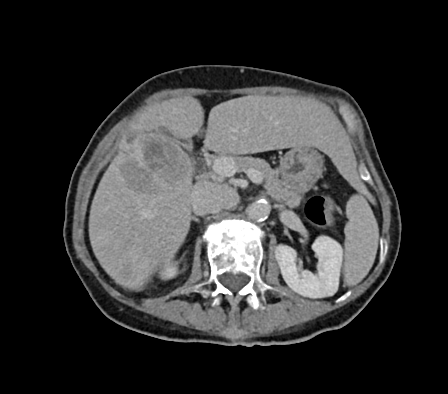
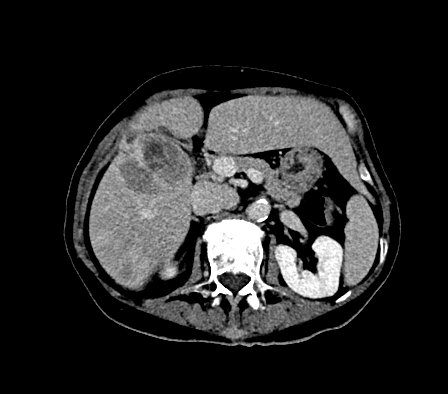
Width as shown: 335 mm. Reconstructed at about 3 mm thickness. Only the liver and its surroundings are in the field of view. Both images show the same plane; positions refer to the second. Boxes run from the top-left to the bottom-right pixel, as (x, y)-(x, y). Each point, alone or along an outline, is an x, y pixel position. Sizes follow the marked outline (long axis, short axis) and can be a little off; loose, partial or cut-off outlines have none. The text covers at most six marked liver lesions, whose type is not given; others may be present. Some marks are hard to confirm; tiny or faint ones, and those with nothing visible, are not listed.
CT of the liver with intravenous contrast, portal venous phase, axial image, soft-tissue window, then liver window.
Description: Two focal liver lesions are marked on this slice. (1) 53 by 42 mm hypoattenuating mass lesion mainly in the right lobe, within (119, 137)-(189, 193). (2) Rounded hypoattenuating lesion, in the right liver lobe, posteriorly, at (126, 274). It is larger on the slices above. Lesion 1 is hypoattenuating to the liver parenchyma by about 20 HU (70 versus 90 HU).
Summary: Two liver lesions in the right lobe, the largest 5.3 cm on this slice.